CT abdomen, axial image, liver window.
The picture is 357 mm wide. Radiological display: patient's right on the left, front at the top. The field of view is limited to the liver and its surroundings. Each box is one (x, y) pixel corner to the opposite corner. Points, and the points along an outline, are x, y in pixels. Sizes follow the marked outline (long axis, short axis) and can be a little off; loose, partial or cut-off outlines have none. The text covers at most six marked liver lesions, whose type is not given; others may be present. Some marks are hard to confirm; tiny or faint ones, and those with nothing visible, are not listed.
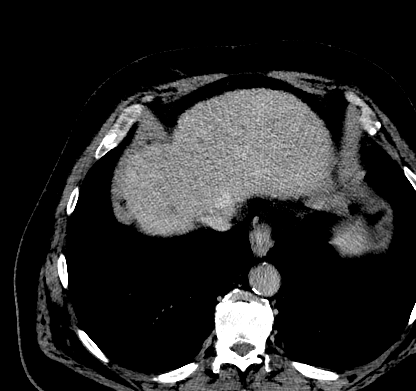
A hypoattenuating focal lesion is seen in the liver; it measures about 7 mm on this slice. It is too small to characterize. It lies within (169, 206) to (176, 212).